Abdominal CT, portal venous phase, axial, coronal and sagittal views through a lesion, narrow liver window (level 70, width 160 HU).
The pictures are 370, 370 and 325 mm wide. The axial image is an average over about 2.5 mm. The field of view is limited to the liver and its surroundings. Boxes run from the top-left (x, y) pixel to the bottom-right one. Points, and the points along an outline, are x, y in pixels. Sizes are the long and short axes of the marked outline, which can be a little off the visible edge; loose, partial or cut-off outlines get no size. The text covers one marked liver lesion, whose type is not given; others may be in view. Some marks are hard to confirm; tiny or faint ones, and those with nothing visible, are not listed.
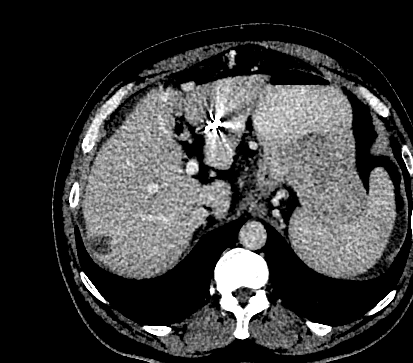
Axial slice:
There is a round poorly enhancing, hypoattenuating lesion in the liver, measuring about 22 by 19 mm. It is hypoattenuating to the liver parenchyma by about 50 HU (35 versus 85 HU). Its edge follows 96,235 105,235 110,238 110,252 109,253 101,255 94,253 90,250 89,241 93,236.
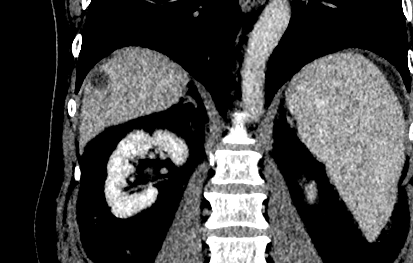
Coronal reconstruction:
20 by 18 mm. Its edge follows 97,70 105,71 110,77 109,84 103,89 96,89 91,86 89,82 89,76 91,72.
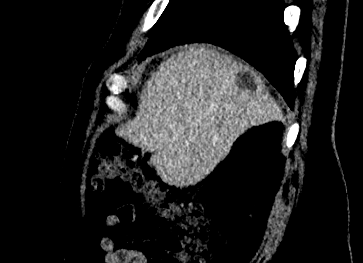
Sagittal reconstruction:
22 by 19 mm. Outline: 239,71 250,71 253,74 256,83 255,89 253,90 241,89 236,86 235,78 236,74.
Impression: The lesion has a longest axial diameter of 22 mm over all slices, spans 19 mm from top to bottom and holds about 4.2 mL.